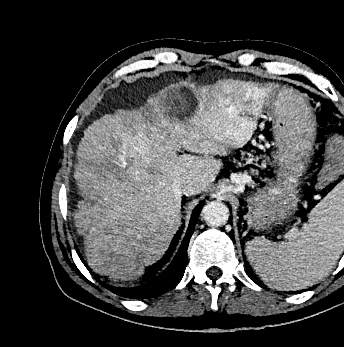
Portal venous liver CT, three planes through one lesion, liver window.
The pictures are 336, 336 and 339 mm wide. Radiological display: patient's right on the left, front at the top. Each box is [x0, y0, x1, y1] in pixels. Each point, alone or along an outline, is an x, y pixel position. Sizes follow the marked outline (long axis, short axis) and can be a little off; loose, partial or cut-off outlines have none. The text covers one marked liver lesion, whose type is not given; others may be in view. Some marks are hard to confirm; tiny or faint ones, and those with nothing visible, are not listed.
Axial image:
This slice shows a round hypoattenuating, poorly enhancing mass in the left hepatic lobe, about 37 by 37 mm. It is hypoattenuating to the liver parenchyma by about 40 HU (35 versus 75 HU). Its bounding box is [160, 86, 197, 121].
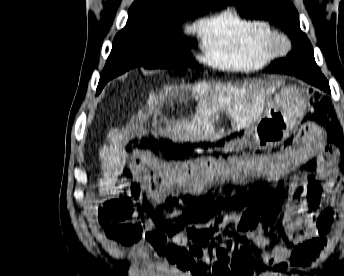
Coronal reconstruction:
51 by 37 mm. Location on the image: [156, 86, 197, 130].
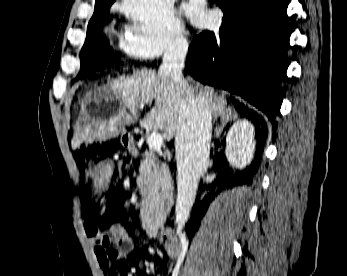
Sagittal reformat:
39 by 35 mm. Its bounding box is [85, 86, 121, 122].
Conclusion: The lesion is 4.2 x 3.6 x 4.4 cm in extent (transverse x anteroposterior x craniocaudal), about 29 mL.